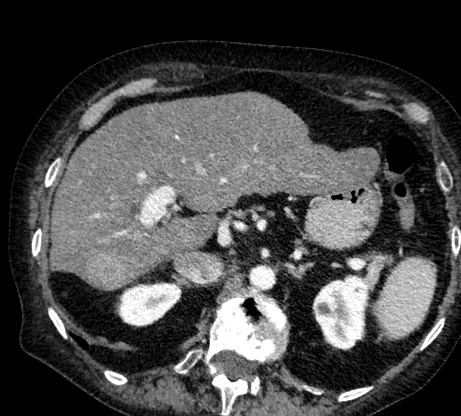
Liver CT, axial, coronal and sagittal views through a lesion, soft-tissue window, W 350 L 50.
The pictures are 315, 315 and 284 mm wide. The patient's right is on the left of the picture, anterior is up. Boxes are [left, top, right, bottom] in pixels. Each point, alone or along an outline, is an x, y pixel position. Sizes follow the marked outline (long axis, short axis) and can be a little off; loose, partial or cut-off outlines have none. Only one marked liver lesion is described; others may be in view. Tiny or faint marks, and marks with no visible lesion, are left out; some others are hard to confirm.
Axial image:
A hyperattenuating lesion is seen in the right liver lobe, posteriorly. It is hyperattenuating to the liver parenchyma by about 30 HU (85 versus 55 HU). Location on the image: (106, 270).
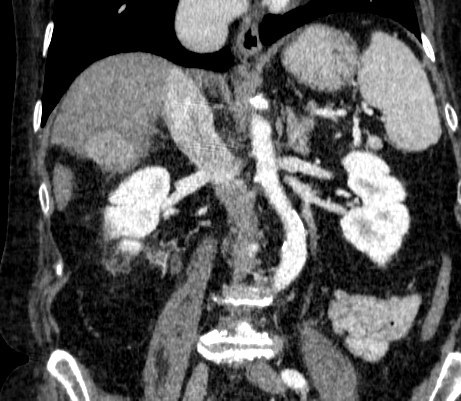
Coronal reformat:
36 x 22 mm. Position: [86, 133, 138, 164].
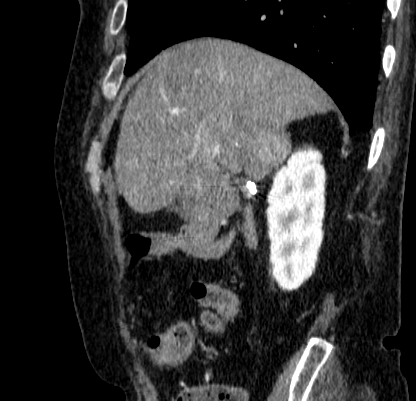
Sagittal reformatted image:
25 x 21 mm. It lies within [256, 133, 286, 164].
Summary: Hyperattenuating lesion in the right liver lobe.